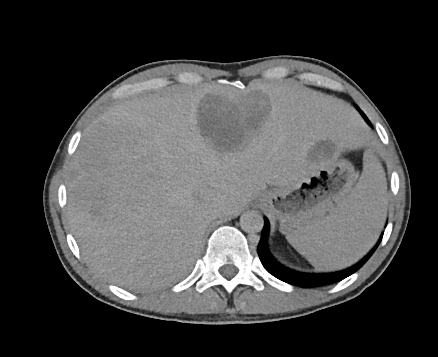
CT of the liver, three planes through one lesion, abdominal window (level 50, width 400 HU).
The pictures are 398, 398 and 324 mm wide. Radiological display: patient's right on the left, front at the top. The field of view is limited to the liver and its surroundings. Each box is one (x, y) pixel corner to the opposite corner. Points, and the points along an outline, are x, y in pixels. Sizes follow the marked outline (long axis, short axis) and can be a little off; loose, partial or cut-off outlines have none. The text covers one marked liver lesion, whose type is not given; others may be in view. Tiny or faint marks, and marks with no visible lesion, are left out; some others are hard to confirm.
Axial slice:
Hypoattenuating lesion in the left liver lobe, about 7.0 x 5.9 cm. It is hypoattenuating to the liver parenchyma by about 40 HU (40 versus 80 HU). Its edge follows 250,90 260,90 265,93 269,99 270,110 260,131 243,148 239,150 232,152 219,152 215,150 206,142 200,133 200,130 197,124 197,109 200,100 208,93 224,94 229,97 232,97 236,92.
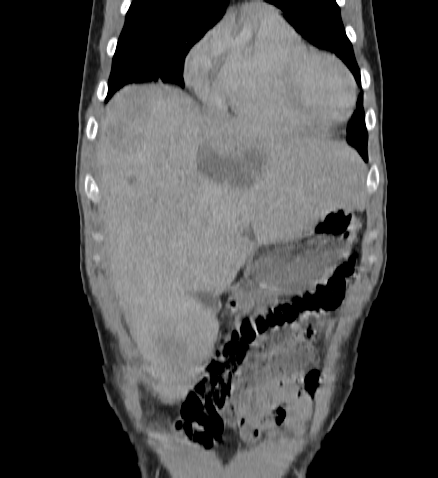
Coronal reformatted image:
Position: (229, 158).
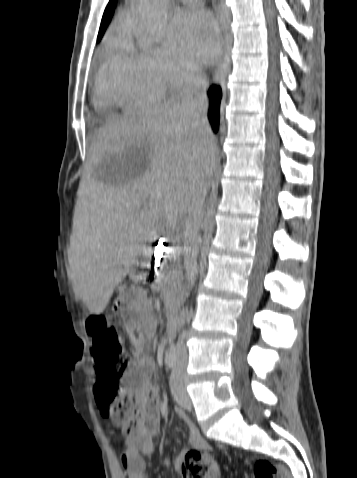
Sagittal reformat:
Location on the image: (125, 155).
IMPRESSION: Hypoattenuating lesion in the left liver lobe.